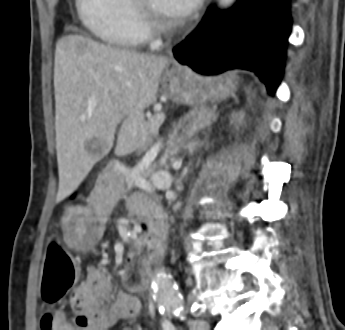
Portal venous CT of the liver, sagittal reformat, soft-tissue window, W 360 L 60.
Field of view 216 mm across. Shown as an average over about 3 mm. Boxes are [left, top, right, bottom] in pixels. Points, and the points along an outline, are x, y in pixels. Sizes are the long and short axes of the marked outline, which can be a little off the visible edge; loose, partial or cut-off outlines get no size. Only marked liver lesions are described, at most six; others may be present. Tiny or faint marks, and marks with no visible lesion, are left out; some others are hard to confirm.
Findings: Two focal liver lesions are marked on this plane. (1) 15 by 14 mm round hypoattenuating, poorly enhancing lesion in the left lobe, outline 93,136 97,136 106,141 107,148 101,156 89,156 84,149 84,142 86,139 92,138. (2) Hypoattenuating focal lesion, in the left lobe, at (79, 45). Lesion 1's attenuation is about 60 HU; the adjacent liver is about 105 HU.
Summary: Multiple liver lesions in the left lobe.